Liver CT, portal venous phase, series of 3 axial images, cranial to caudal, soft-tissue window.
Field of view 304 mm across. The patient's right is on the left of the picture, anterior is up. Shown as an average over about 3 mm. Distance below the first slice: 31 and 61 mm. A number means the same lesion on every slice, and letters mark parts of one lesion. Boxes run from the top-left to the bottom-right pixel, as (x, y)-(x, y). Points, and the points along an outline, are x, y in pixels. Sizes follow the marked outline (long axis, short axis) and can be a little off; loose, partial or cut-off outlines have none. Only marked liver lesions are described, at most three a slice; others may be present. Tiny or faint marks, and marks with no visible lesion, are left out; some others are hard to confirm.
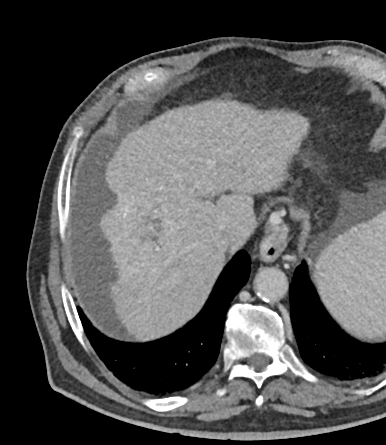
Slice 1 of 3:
(1) Round hypoattenuating focal lesion in the right liver lobe, about 20 x 19 mm. Its attenuation is about 75 HU; the adjacent liver is about 100 HU. Location on the image: (140, 217)-(161, 241).
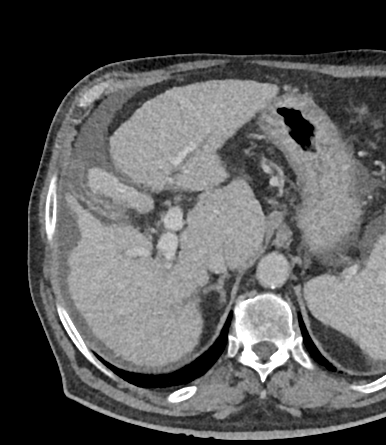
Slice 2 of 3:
No marked lesion here. Liver attenuation is about 95 HU.
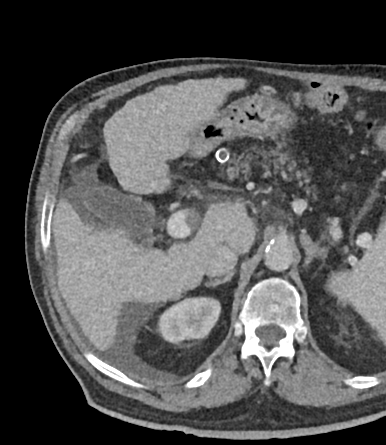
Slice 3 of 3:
No focal liver lesion is marked on this slice. Liver attenuation is about 95 HU.
Summary: One liver lesion is marked in the scan in the right lobe.